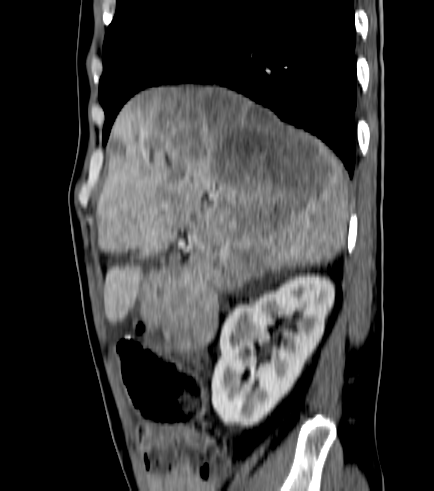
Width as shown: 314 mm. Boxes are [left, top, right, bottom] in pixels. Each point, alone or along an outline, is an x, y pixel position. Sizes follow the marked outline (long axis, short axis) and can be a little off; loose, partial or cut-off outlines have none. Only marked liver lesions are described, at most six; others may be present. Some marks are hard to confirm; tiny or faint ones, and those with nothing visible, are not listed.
Abdominal CT, sagittal reformatted image, liver window, W 200 L 70.
On this image: There are at least three marked areas on this plane; they are parts of at least two liver lesions. (1a) Large hypoattenuating part, mostly in the right hepatic lobe, subcapsular, at (264, 174). (2) 15 by 12 mm hypoattenuating lesion in the liver, subcapsular, outline 111,138 121,138 121,141 125,145 124,155 112,155 112,152 109,151 109,142 111,141. (1b) Hypoattenuating part, in the right lobe, at (215, 260). Part 1a's attenuation is about 55 HU; the adjacent liver is about 80 HU. It may consist of adjoining lesions.
Conclusion: Multiple liver lesions. All are hypoattenuating to the liver.